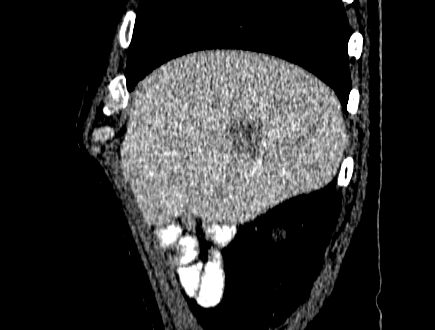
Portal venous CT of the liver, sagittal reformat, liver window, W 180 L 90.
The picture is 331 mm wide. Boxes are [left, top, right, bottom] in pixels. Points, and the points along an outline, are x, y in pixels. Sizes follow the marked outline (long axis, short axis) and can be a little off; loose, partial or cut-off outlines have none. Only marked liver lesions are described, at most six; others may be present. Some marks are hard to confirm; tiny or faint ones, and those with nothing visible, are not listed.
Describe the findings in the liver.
This plane shows a hypoattenuating lesion in the right hepatic lobe, about 34 by 27 mm.
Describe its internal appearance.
It measures about 75 HU against about 110 HU in the liver around it.
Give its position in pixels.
Its edge follows 232,118 248,118 259,126 261,131 261,138 260,143 257,147 257,154 254,157 248,154 233,154 231,151 225,135 225,130.